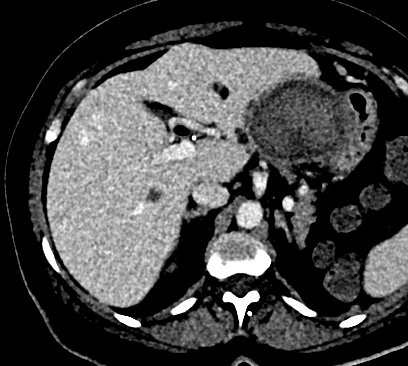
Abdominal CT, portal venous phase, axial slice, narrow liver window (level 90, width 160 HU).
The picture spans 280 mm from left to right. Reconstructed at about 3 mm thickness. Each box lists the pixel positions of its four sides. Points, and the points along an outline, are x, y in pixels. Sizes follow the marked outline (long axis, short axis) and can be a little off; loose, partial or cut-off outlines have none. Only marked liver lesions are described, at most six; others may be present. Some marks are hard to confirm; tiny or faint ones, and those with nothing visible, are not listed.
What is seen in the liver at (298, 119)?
Large hypoattenuating, poorly enhancing lesion mostly in the left hepatic lobe. Its attenuation is about 55 HU; the adjacent liver is about 110 HU.
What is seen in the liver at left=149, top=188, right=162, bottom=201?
Rounded hypoattenuating, poorly enhancing lesion in the right hepatic lobe, about 1.0 x 1.0 cm. Its attenuation is about 50 HU; the adjacent liver is about 115 HU. It is well defined.